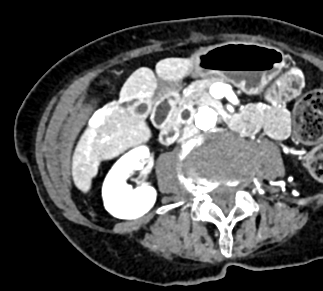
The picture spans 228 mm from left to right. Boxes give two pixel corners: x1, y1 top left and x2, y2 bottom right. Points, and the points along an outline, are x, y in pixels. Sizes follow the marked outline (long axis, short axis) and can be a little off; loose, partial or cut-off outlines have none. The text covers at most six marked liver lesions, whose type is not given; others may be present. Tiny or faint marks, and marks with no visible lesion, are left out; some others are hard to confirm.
CT abdomen, portal venous phase, axial slice, soft-tissue window, W 360 L 60.
- Findings: There is an oval markedly hyperattenuating lesion in the right liver lobe, abutting the liver capsule, measuring about 1.7 x 1.0 cm.
- Appearance: A markedly hyperattenuating focus of over 300 HU lies within it at (98, 118).
- Position: Its edge follows 100,107 106,107 107,109 107,112 103,118 103,122 100,125 89,124 89,118.
- Impression: Oval markedly hyperattenuating lesion in the right liver lobe, up to 1.7 cm here.